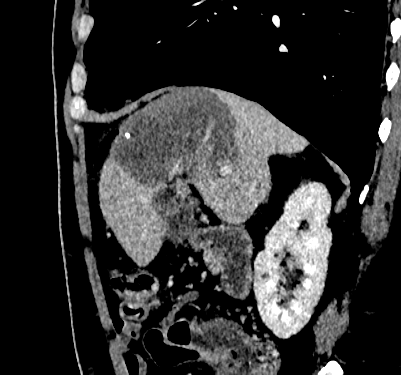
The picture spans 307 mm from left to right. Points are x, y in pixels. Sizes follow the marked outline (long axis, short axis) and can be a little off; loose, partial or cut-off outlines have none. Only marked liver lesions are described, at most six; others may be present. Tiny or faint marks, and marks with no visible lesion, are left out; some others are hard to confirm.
Portal venous CT of the liver, sagittal reconstruction, liver window, W 200 L 70.
FINDINGS: This plane shows a hypoattenuating, poorly enhancing lesion mostly in the right hepatic lobe, abutting the liver capsule, about 96 by 62 mm. It is hypoattenuating to the liver parenchyma by about 40 HU (45 versus 85 HU).
Conclusion: Hypoattenuating, poorly enhancing lesion, 9.6 cm, mostly in the right hepatic lobe.